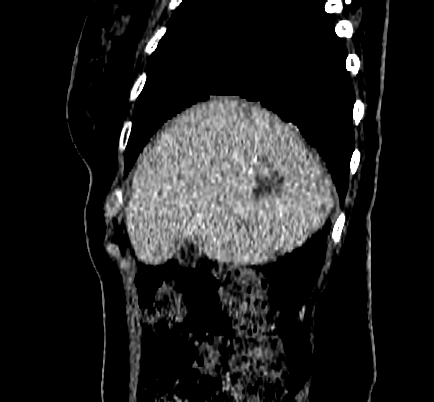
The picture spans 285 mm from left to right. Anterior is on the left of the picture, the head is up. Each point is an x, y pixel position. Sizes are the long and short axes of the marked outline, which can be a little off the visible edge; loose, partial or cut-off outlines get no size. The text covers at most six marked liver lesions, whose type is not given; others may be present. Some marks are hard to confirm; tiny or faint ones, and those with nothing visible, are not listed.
Abdominal CT, portal venous phase, sagittal reformat, narrow liver window (level 90, width 180 HU).
Hypoattenuating, poorly enhancing focal lesion in the right hepatic lobe, about 24 x 18 mm. It is hypoattenuating to the liver parenchyma by about 50 HU (55 versus 105 HU).